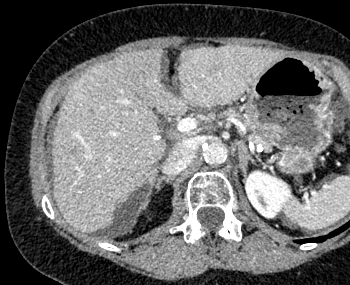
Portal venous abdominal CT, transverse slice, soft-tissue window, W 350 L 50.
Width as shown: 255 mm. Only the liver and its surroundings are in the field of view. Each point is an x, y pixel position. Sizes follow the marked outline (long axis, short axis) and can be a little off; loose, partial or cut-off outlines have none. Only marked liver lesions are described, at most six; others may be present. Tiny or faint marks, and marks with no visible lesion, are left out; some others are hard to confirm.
Findings: A hypoattenuating lesion is seen in the right liver lobe. It is larger on the slices below. Location on the image: (73, 152).
Impression: Hypoattenuating lesion in the right liver lobe.